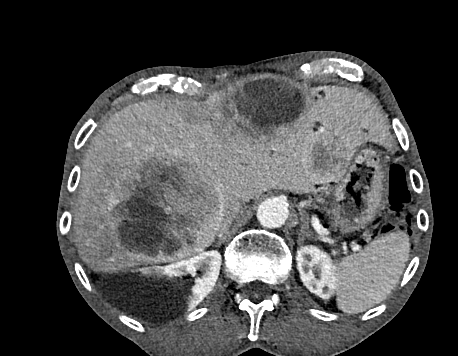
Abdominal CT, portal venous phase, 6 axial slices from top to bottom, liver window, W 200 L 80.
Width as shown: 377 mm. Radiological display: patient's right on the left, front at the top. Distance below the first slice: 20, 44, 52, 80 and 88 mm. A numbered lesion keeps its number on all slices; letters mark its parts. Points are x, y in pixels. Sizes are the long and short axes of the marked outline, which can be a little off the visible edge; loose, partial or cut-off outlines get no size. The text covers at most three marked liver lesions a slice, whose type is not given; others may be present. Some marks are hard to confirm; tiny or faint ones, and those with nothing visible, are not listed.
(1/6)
This slice shows three marked liver lesions. (1) Rounded hypoattenuating mass lesion, 94 by 83 mm, mainly in the right lobe, at (165, 210). (2) Large poorly enhancing, hypoattenuating mass lesion, in the left hepatic lobe, at (263, 104). It is larger on the slices below. (3) 34 by 29 mm round hypoattenuating mass in the left liver lobe, at (327, 157). Lesion 1 is hypoattenuating to the liver parenchyma by about 30 HU (60 versus 90 HU). It is partially enhancing, ranging from about 25 to 100 HU.
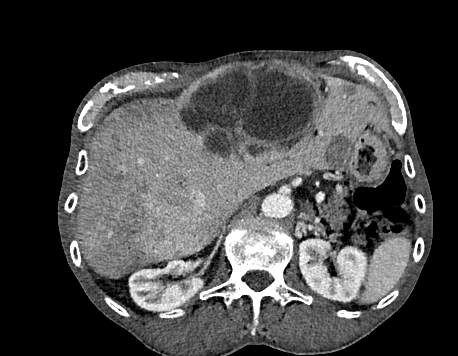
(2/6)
At least four marked liver lesions are seen on this slice. (2) Oval hypoattenuating mass, 117 by 74 mm, mostly in the left hepatic lobe, at (247, 110). (3) 28 by 23 mm hypoattenuating lesion in the left hepatic lobe, at (339, 152). (1) Lobulated faintly hypoattenuating lesion in the right lobe, at (172, 194). This slice passes near its lower end. Lesion 2 measures about 30 HU against about 90 HU in the liver around it.
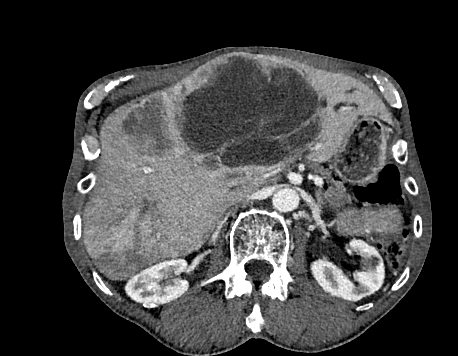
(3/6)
There are three marked areas on this slice; they are parts of two liver lesions. (2a) 119 by 92 mm hypoattenuating part mainly in the left lobe, at (252, 111). (2b) Hypoattenuating, poorly enhancing part, 49 by 44 mm, mostly in the right hepatic lobe, at (146, 126). (4) Hypoattenuating lesion, in the right liver lobe, at (132, 259). Part 2a is hypoattenuating to the liver parenchyma by about 65 HU (30 versus 95 HU).
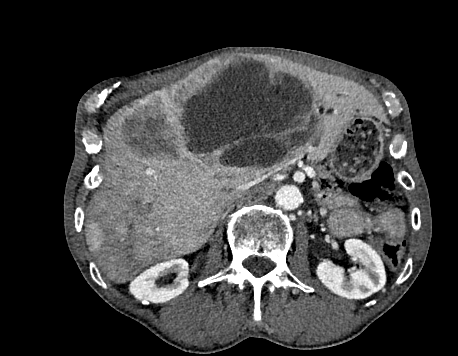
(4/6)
One marked liver lesion appears as two separate parts on this slice. (2a) Hypoattenuating part, 114 by 92 mm, mostly in the left hepatic lobe, at (247, 116). (2b) 54 by 45 mm rounded poorly enhancing, hypoattenuating part mainly in the right lobe, at (146, 131). Part 2a measures about 30 HU against about 95 HU in the liver around it.
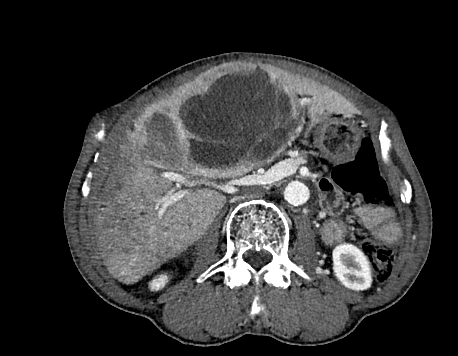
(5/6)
One marked liver lesion appears as two separate parts on this slice. (2a) Hypoattenuating part, 96 by 79 mm, mainly in the left lobe, at (244, 116). (2b) 47 by 36 mm oval hypoattenuating part mainly in the right lobe, at (161, 142). Part 2a is hypoattenuating to the liver parenchyma by about 55 HU (35 versus 90 HU). It is well circumscribed.
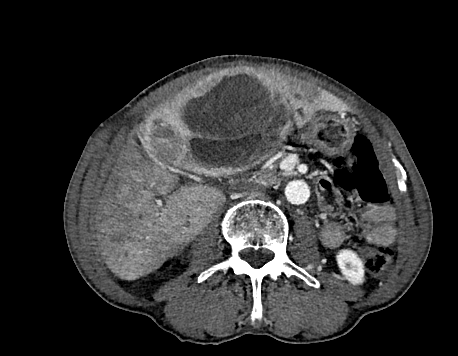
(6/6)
This slice shows at least two marked areas that join into one lesion outside it. (2a) 88 by 77 mm round hypoattenuating, poorly enhancing part mostly in the left hepatic lobe, at (237, 119). (2b) 38 by 26 mm oval faintly hypoattenuating part mostly in the right hepatic lobe, at (166, 143). Part 2a is hypoattenuating to the liver parenchyma by about 50 HU (35 versus 85 HU).
IMPRESSION: Five marked liver lesions are seen on these slices in both lobes.